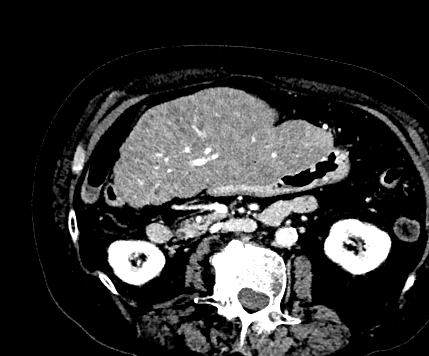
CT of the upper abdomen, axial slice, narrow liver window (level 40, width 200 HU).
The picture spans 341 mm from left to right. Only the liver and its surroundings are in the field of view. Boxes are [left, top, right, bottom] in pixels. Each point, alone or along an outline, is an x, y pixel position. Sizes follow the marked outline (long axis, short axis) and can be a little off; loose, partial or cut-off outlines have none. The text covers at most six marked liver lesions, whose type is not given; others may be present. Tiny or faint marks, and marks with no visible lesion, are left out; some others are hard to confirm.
On this image: A round faintly hypoattenuating lesion is seen in the liver; it measures about 13 x 11 mm on this slice. It measures about 40 HU against about 55 HU in the liver around it. Its edge follows 169,105 174,105 178,107 181,111 180,116 176,118 169,117 166,113.
Impression: Round faintly hypoattenuating lesion, 1.3 cm, in the liver.